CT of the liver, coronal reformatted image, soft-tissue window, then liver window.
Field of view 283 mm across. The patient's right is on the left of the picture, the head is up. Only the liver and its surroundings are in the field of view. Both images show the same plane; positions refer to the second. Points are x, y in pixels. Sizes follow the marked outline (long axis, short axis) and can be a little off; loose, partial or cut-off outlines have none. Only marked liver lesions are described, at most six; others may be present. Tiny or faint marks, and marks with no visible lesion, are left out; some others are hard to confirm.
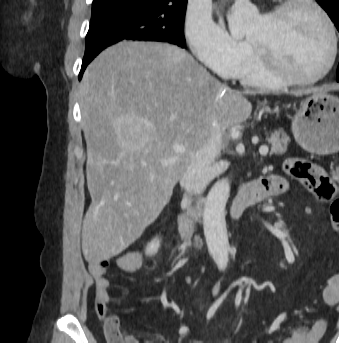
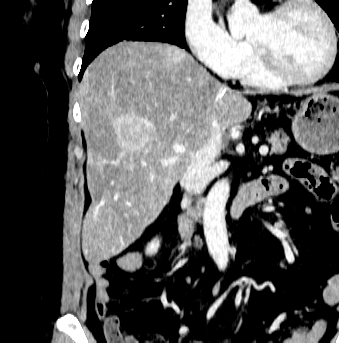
Description: This plane shows at least two marked liver lesions. (1) 30 by 25 mm round hyperattenuating lesion in the right lobe, at (132, 130). (2) Hyperattenuating lesion, in the liver, subcapsular, at (172, 53). Lesion 1 is hyperattenuating to the liver parenchyma by about 20 HU (90 versus 70 HU).
Summary: Multiple liver lesions, up to 3.0 cm here.